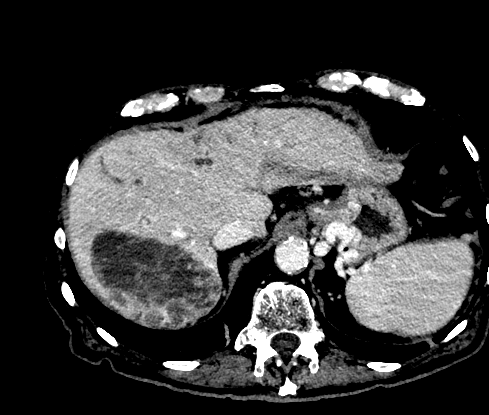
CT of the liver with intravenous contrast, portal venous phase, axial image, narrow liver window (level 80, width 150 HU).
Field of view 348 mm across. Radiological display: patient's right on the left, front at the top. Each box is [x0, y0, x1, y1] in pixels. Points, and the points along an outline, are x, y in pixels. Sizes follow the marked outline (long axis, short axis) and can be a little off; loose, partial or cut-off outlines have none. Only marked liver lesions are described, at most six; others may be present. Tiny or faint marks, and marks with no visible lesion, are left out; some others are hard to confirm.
Findings: Hypoattenuating mass lesion in the right hepatic lobe, about 97 x 60 mm. It measures about 45 HU against about 105 HU in the liver around it. It enhances only in part, measuring from about 25 to 85 HU. It lies within [92, 231, 220, 327].
IMPRESSION: Hypoattenuating mass lesion, 9.7 cm, in the right hepatic lobe.